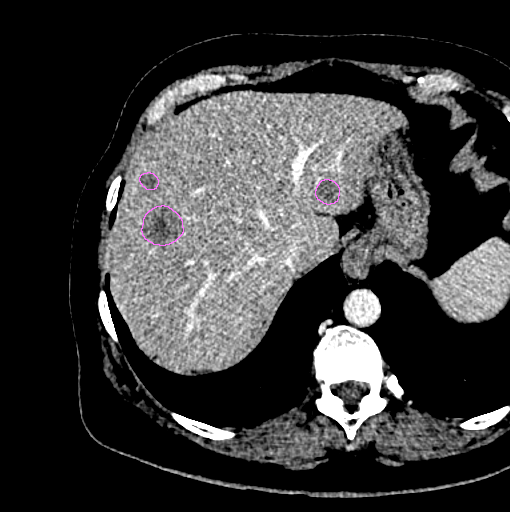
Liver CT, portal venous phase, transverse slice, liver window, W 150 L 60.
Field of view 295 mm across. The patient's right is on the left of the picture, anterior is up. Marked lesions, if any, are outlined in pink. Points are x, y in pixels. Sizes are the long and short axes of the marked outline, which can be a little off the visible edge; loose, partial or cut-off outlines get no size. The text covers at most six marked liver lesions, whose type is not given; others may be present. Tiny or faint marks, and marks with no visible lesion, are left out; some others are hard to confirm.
{"findings": "This slice shows three marked liver lesions. (1) Hypoattenuating lesion, 24 x 22 mm, in the right hepatic lobe, at (162, 226). (2) 14 x 13 mm round hypoattenuating lesion in the left lobe, at (327, 191). (3) 11 x 9 mm round hypoattenuating lesion in the right hepatic lobe, at (148, 180).", "appearance": "Lesion 1 measures about 50 HU against about 75 HU in the liver around it.", "impression": "Multiple liver lesions in both lobes, up to 2.4 cm here. All are hypoattenuating to the liver."}